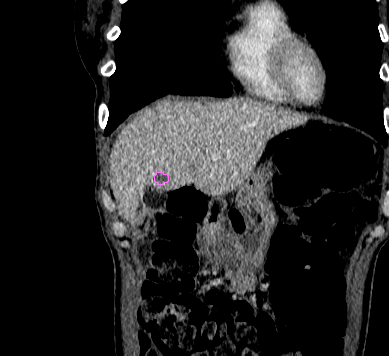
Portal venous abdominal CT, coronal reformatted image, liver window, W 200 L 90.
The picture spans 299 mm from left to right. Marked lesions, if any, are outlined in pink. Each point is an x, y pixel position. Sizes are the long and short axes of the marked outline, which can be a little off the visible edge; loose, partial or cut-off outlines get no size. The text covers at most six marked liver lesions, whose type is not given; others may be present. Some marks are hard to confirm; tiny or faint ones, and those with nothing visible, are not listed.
This plane shows a rounded poorly enhancing, hypoattenuating lesion in the liver, about 1.0 x 0.8 cm. It is hypoattenuating to the liver parenchyma by about 40 HU (60 versus 100 HU).